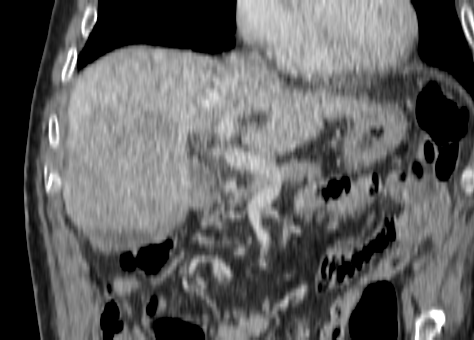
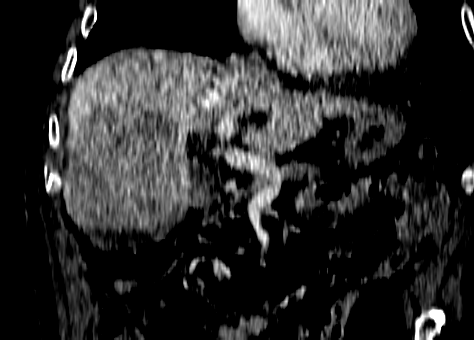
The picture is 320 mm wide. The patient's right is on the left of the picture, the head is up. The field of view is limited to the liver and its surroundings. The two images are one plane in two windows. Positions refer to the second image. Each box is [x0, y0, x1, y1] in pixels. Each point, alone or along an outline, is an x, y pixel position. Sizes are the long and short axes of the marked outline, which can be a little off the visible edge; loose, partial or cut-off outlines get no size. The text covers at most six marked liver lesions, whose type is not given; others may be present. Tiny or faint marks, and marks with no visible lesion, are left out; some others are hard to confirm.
CT abdomen with intravenous contrast, portal venous phase, coronal reformat, shown in an abdominal window and a narrow liver window.
- Findings: This plane shows a large hypoattenuating lesion in the right hepatic lobe, abutting the liver capsule.
- Appearance: It measures about 90 HU against about 120 HU in the liver around it. It shows heterogeneous contrast enhancement, from about 45 to 115 HU.
- Position: (118, 192).
- Impression: Large hypoattenuating lesion in the right hepatic lobe on this plane.